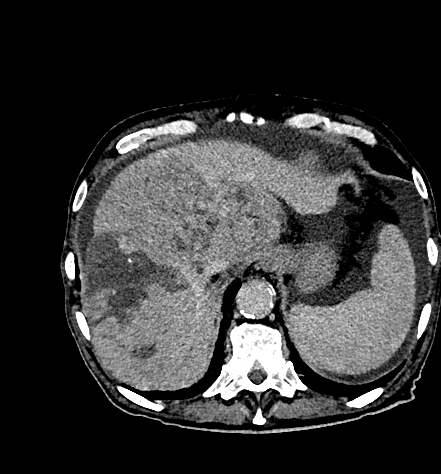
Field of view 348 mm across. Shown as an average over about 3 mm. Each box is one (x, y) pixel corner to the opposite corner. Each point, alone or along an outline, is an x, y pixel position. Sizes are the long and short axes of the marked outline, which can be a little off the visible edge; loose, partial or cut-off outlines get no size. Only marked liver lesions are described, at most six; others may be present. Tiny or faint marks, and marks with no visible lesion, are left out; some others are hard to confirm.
CT of the upper abdomen, axial image, liver window.
{"findings": "At least two marked liver lesions are seen on this slice. (1) Oval heterogeneous lesion, 136 x 84 mm, mostly in the right hepatic lobe, within (83, 233) to (203, 389). (2) Large heterogeneous mass lesion in the liver, at (251, 222).", "appearance": "Lesion 1 is heterogeneous, ranging from about 20 to 80 HU.", "impression": "Multiple liver lesions in both lobes."}